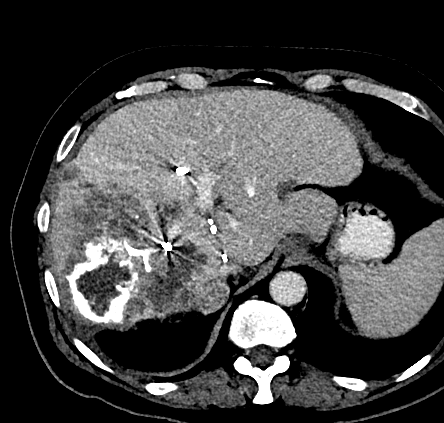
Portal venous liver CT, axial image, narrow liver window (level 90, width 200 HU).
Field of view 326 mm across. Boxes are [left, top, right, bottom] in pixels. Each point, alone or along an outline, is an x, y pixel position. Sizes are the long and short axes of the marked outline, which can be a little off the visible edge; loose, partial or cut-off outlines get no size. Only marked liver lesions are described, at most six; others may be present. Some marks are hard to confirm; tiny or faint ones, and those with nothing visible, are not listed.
FINDINGS: At least two marked liver lesions are seen on this slice. (1) Large heterogeneous mass, mostly in the right hepatic lobe, subcapsular, at (127, 269). (2) Ovoid hypoattenuating focal lesion, 1.3 x 1.0 cm, in the right liver lobe, outline 69,167 77,168 79,173 76,178 65,180 62,177 62,174 63,171. Lesion 1 contains markedly hyperattenuating material (over 300 HU) at (118, 302).
Impression: Multiple liver lesions in the right lobe.